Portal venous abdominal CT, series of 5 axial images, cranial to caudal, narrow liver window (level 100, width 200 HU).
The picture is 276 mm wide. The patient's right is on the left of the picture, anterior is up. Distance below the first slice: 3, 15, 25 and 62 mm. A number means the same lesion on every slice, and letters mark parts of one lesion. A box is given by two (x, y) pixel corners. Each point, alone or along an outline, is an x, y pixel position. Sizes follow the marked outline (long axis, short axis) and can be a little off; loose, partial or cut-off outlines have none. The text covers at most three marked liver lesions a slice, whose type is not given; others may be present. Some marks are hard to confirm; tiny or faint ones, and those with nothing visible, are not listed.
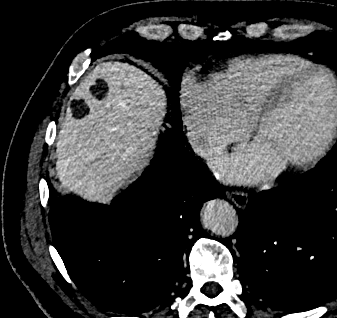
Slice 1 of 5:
Two focal liver lesions are marked on this slice. (1) 17 x 16 mm rounded hypoattenuating lesion in the right lobe, toward the front, within (70, 99)-(88, 118). (2) 17 x 15 mm hypoattenuating focal lesion in the liver, within (90, 79)-(107, 99). Lesion 1 measures about 15 HU against about 125 HU in the liver around it. It is well defined.
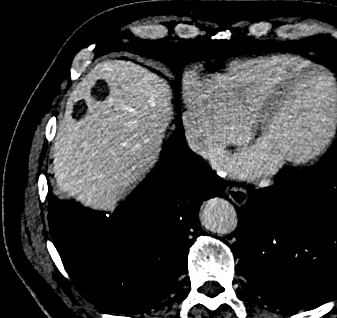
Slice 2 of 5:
Two focal liver lesions are marked on this slice. (2) Rounded hypoattenuating lesion, 17 x 15 mm, in the liver, within (91, 80)-(108, 100). (1) Ovoid hypoattenuating lesion, 17 x 13 mm, in the right liver lobe, within (71, 100)-(87, 119). Lesion 2 measures about 15 HU against about 125 HU in the liver around it. It is well defined.
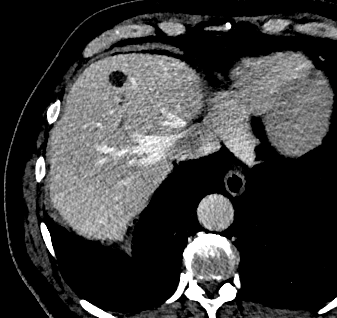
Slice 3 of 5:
(3) There is a rounded hypoattenuating lesion in the liver, measuring about 15 x 12 mm. It measures about 10 HU against about 120 HU in the liver around it. It is well defined. Location on the image: (109, 71)-(126, 85).
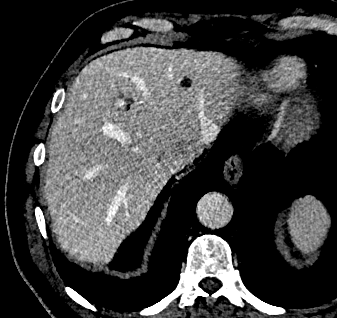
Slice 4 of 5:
(4) There is a hypoattenuating focal lesion in the left lobe, measuring about 9 mm. It is too small to characterize. Location on the image: (181, 77)-(191, 87).
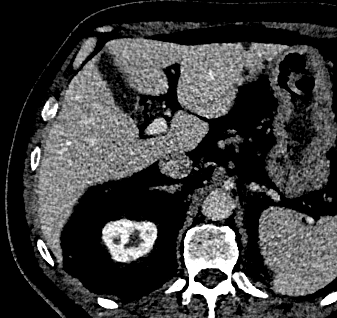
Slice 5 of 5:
This slice shows two marked liver lesions. (5) 8 mm hypoattenuating lesion in the left hepatic lobe, within (241, 67)-(249, 76). (6) Hypoattenuating lesion, 6 mm, in the left lobe, abutting the liver capsule, within (243, 43)-(248, 49). Lesion 5 is too small to characterize.
IMPRESSION: The scan holds six marked liver lesions in both lobes. The largest is 1.6 x 1.8 x 1.9 cm in extent (transverse x anteroposterior x craniocaudal), about 2.5 mL. Together the marked lesions hold about 7 mL.